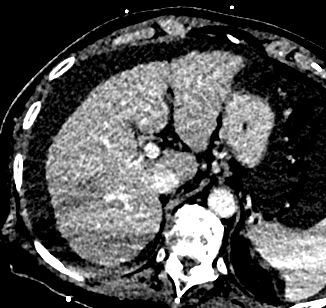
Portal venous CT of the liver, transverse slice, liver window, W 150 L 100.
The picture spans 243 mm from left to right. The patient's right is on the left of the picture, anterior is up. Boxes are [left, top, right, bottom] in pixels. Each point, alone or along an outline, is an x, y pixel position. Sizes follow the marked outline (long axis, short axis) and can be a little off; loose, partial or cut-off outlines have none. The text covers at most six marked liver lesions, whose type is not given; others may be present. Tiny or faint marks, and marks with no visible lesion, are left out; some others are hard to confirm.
A hypoattenuating focal lesion is seen in the right liver lobe. It is hypoattenuating to the liver parenchyma by about 20 HU (90 versus 110 HU). Position: (73, 201).